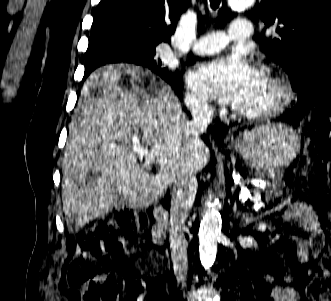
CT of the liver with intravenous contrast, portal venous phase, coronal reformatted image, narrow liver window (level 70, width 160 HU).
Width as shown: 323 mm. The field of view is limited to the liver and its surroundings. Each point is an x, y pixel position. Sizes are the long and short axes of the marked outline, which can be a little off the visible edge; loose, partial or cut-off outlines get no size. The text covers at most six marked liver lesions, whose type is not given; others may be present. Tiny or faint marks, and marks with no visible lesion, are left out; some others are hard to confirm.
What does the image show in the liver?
This plane shows five marked liver lesions. (1) Lobulated hypoattenuating lesion mainly in the right lobe, subcapsular, 45 by 31 mm overall, at (146, 83). (2) 18 by 15 mm round hypoattenuating, poorly enhancing lesion in the right hepatic lobe, at (94, 91). (3) Poorly enhancing, hypoattenuating focal lesion, in the right lobe, at (90, 176). Only its margin lies in this plane. (4) Hypoattenuating, poorly enhancing lesion in the right liver lobe, at (120, 199). This plane passes near its edge. (5) 7 mm hypoattenuating lesion in the right hepatic lobe, at (77, 117). Lesion 5 is too small to characterize.
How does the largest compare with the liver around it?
Lesion 1 measures about 30 HU against about 80 HU in the liver around it. It is partially enhancing, ranging from about 0 to 65 HU. Its outline is notched, as when neighboring lesions touch.